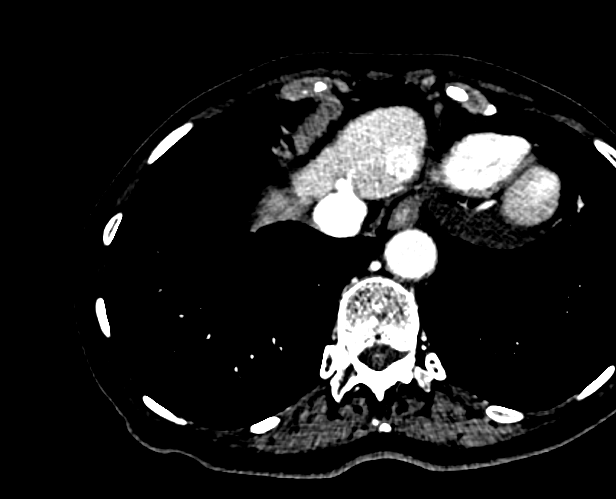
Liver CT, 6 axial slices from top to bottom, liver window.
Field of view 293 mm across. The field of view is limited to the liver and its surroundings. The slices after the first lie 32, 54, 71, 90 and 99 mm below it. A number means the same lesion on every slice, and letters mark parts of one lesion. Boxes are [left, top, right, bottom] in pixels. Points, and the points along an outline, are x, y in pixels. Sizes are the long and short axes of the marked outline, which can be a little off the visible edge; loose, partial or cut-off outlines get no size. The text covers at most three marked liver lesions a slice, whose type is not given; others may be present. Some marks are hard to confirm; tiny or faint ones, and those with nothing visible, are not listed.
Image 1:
(1) This slice shows a rounded hyperattenuating focal lesion in the liver, about 1.5 x 1.3 cm. Its attenuation is about 225 HU; the adjacent liver is about 175 HU. Its bounding box is [387, 147, 414, 176].
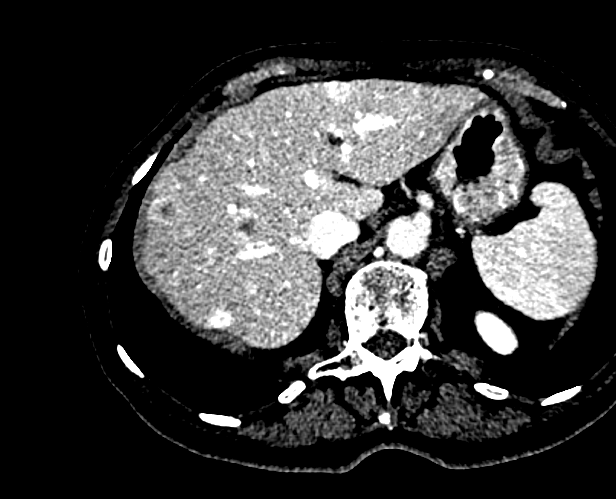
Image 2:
Four marked liver lesions are seen on this slice. (2) Rounded hyperattenuating lesion, 1.0 x 0.9 cm, in the right lobe, within [211, 309, 230, 327]. (3) Hypoattenuating lesion, in the right hepatic lobe, at (166, 210). (4) Hypoattenuating focal lesion, 0.8 cm, in the right lobe, within [240, 220, 255, 234].
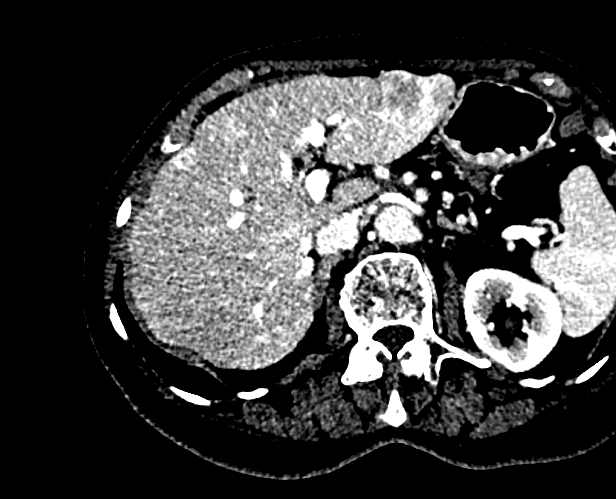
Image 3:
(5) A heterogeneous lesion is seen in the left hepatic lobe. It is heterogeneous, ranging from about 110 to 225 HU. It lies at (407, 95).
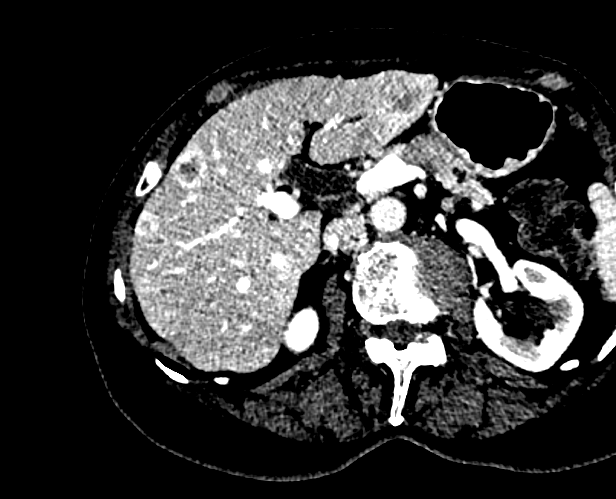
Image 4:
Three focal liver lesions are marked on this slice. (5) Hypoattenuating focal lesion, 1.7 x 1.4 cm, in the left lobe, within [387, 82, 422, 112]. (6) Hypoattenuating focal lesion in the right hepatic lobe, at (190, 168). (7) 1.0 x 0.7 cm slightly hyperattenuating focal lesion in the right lobe, abutting the liver capsule, within [137, 214, 153, 233]. Lesion 5's attenuation is about 135 HU; the adjacent liver is about 165 HU.
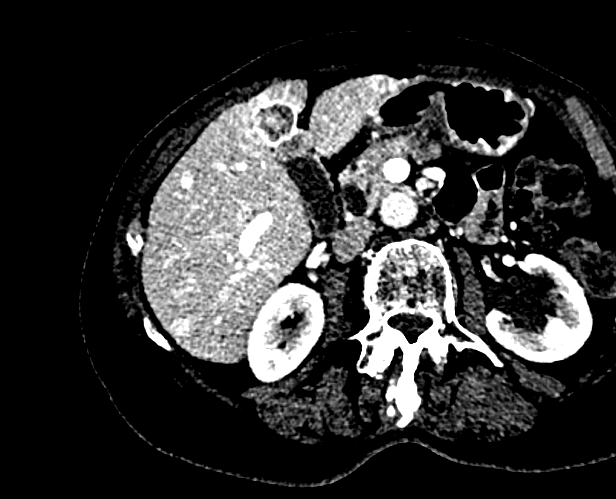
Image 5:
(8) A rounded hypoattenuating focal lesion is seen in the liver; it measures about 1.8 x 1.7 cm on this slice. It measures about 120 HU against about 170 HU in the liver around it. Its bounding box is [258, 105, 292, 138].
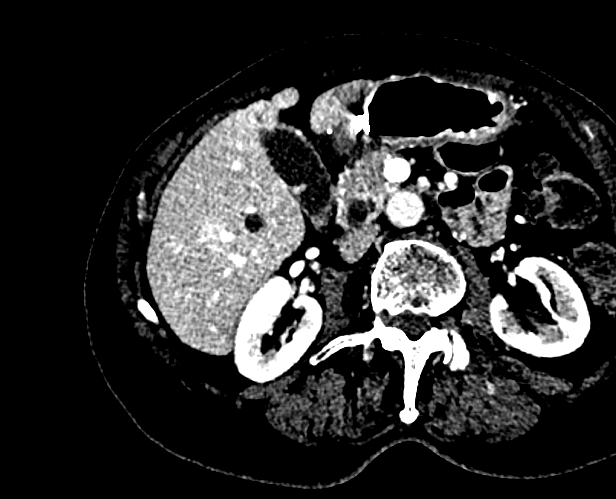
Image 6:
(9) Hypoattenuating lesion in the right lobe, about 0.9 cm. At this size it is too small to characterize. It lies within [245, 214, 262, 231].
Conclusion: More than 15 liver lesions are marked in the scan in both lobes.